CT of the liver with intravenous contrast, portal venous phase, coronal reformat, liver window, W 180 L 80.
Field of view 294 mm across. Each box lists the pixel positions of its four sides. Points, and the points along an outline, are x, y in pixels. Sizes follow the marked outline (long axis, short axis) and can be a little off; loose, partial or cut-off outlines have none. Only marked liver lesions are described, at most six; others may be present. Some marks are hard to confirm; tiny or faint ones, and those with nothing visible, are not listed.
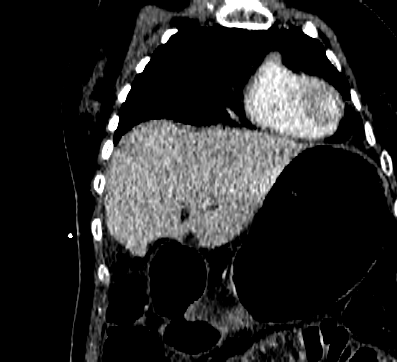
On this image: This plane shows a rounded hypoattenuating lesion in the liver, subcapsular, about 1.2 x 1.0 cm. It is hypoattenuating to the liver parenchyma by about 85 HU (0 versus 85 HU). Its margin is well defined. Its outline runs through (186, 232) (193, 232) (193, 234) (197, 238) (196, 245) (186, 245) (186, 243) (183, 242) (183, 235) (185, 235).
IMPRESSION: Rounded hypoattenuating lesion in the liver, 1.2 cm on this plane.